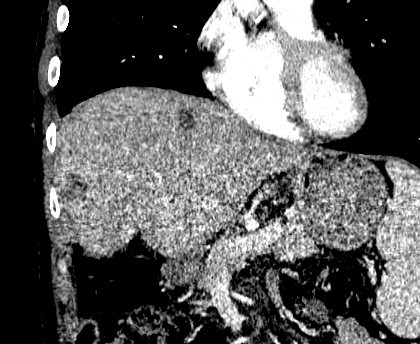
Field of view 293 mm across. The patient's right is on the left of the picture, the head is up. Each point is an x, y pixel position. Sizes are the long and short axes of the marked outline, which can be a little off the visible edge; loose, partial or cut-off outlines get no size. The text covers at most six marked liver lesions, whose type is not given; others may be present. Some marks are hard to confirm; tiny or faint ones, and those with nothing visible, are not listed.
Liver CT, coronal reconstruction, liver window.
- Findings: Two marked liver lesions are seen on this plane. (1) 20 x 15 mm hypoattenuating lesion in the right liver lobe, at (76, 184). (2) 16 x 15 mm rounded hypoattenuating lesion in the liver, at (188, 119).
- Appearance: Lesion 1 measures about 50 HU against about 95 HU in the liver around it.
- Impression: Multiple liver lesions, up to 2.0 cm here.